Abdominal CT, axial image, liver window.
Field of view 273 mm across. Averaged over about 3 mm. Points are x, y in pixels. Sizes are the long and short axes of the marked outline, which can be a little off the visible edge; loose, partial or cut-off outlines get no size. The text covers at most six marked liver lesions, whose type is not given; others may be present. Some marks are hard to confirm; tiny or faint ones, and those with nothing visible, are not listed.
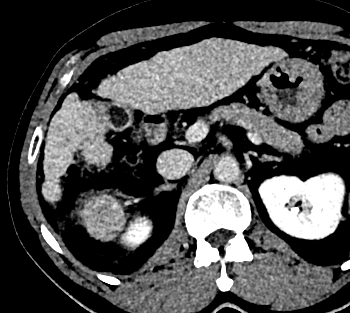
- Findings: There is a mildly hypoattenuating lesion in the right lobe, toward the back.
- Appearance: Its attenuation is about 95 HU; the adjacent liver is about 110 HU.
- Position: It lies at (101, 215).
- Impression: Mildly hypoattenuating lesion in the right lobe on this slice.